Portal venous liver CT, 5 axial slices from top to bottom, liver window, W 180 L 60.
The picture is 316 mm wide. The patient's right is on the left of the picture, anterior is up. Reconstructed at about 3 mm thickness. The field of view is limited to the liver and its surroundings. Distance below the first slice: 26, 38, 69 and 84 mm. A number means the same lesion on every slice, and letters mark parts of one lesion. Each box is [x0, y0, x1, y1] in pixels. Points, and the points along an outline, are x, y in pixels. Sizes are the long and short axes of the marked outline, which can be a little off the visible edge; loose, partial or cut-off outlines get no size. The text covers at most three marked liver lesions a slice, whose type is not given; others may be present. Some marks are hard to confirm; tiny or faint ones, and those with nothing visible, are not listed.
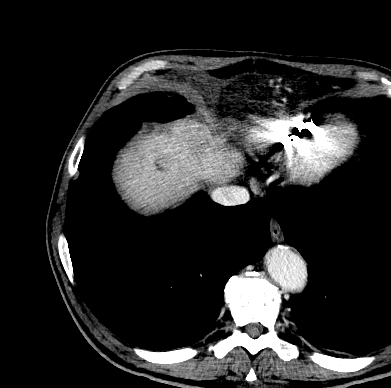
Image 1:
(1) A rounded hypoattenuating, poorly enhancing lesion is seen in the liver; it measures about 1.0 x 0.9 cm on this slice. It is hypoattenuating to the liver parenchyma by about 35 HU (55 versus 90 HU). Location on the image: [155, 161, 164, 170].
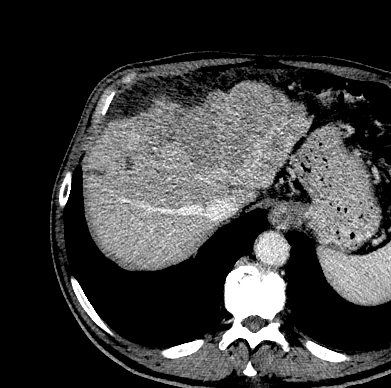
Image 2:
Three marked liver lesions are seen on this slice. (2) Large nearly isoattenuating lesion mostly in the left hepatic lobe, at (224, 136). (3) Hypoattenuating focal lesion, 1.0 x 0.8 cm, in the right liver lobe, within [123, 157, 132, 169]. (4) Hypoattenuating focal lesion, in the right hepatic lobe, at (97, 172). Lesion 2's attenuation is about 65 HU; the adjacent liver is about 70 HU.
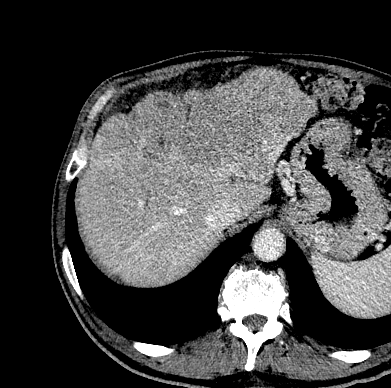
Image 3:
(2) A large nearly isoattenuating mass lesion is seen mostly in the left hepatic lobe. Its attenuation is about 70 HU; the adjacent liver is about 75 HU. It may consist of adjoining lesions. It lies at (247, 119).
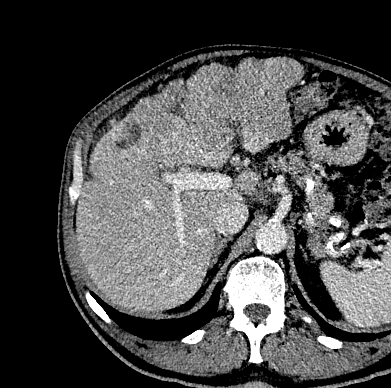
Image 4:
This slice shows at least two marked liver lesions. (2) Hypoattenuating focal lesion, in the liver, at (174, 105). This slice passes near its lower end. (5) Hypoattenuating, poorly enhancing lesion, 2.6 x 1.8 cm, in the right lobe, within [115, 123, 142, 148]. Lesion 2 measures about 50 HU against about 70 HU in the liver around it.
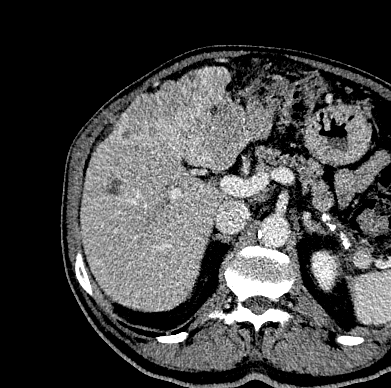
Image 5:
This slice shows at least two marked liver lesions. (6) Large nearly isoattenuating mass mainly in the left lobe, subcapsular, at (212, 130). (7) Hypoattenuating lesion, 1.4 x 1.1 cm, in the right lobe, within [106, 180, 120, 194].
IMPRESSION: Seven marked liver lesions are seen on these slices in both lobes.